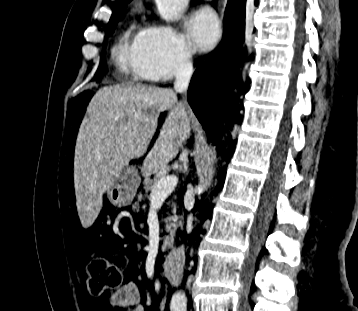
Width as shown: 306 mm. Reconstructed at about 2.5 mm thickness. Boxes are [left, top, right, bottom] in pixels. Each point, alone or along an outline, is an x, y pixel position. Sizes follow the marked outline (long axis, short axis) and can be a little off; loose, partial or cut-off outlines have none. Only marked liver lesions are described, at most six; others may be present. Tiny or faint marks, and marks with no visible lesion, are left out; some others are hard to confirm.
Portal venous liver CT, sagittal reformat, liver window.
Description: Two focal liver lesions are marked on this plane. (1) Poorly enhancing, hypoattenuating lesion in the left lobe, at (151, 110). (2) Hypoattenuating focal lesion in the liver, at (176, 139). This plane passes near its edge. Lesion 1 is hypoattenuating to the liver parenchyma by about 30 HU (55 versus 85 HU).
Conclusion: Multiple liver lesions.